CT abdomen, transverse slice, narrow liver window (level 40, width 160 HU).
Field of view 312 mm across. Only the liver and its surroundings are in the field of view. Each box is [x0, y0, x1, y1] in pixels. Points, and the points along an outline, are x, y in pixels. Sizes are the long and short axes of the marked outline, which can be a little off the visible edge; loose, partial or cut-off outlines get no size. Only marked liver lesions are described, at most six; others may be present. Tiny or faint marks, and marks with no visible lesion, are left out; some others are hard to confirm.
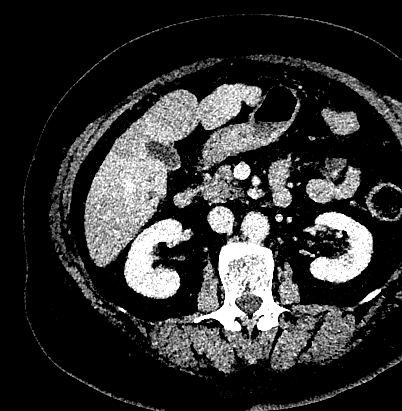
There is a hypoattenuating focal lesion in the right hepatic lobe. This slice passes near its lower end. Location on the image: (151, 195).